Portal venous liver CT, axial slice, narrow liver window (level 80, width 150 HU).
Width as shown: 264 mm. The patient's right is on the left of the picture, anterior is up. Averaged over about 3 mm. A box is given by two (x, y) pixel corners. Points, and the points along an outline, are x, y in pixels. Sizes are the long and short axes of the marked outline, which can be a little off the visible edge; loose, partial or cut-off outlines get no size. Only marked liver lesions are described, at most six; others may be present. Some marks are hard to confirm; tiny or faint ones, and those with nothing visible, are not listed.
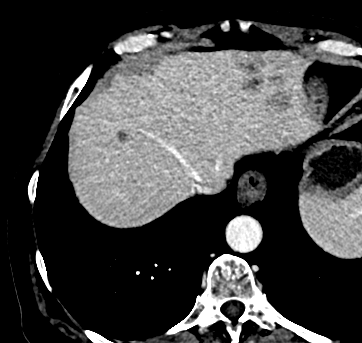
FINDINGS: Four marked liver lesions are seen on this slice. (1) Lobulated hypoattenuating lesion, 28 x 20 mm overall, in the left lobe, within (237, 54)-(265, 89). (2) 17 x 14 mm rounded hypoattenuating lesion in the left hepatic lobe, within (267, 90)-(289, 109). (3) 8 mm hypoattenuating focal lesion in the right hepatic lobe, within (117, 131)-(127, 141). (4) Hypoattenuating focal lesion, 6 mm, in the left hepatic lobe, within (273, 76)-(280, 81). Lesions 3 and 4 are too small to characterize. Lesion 1 is hypoattenuating to the liver parenchyma by about 20 HU (80 versus 100 HU). It could be a cluster of lesions or two adjacent lesions that have merged.
Summary: Multiple liver lesions in both lobes, up to 2.8 cm here. All are hypoattenuating to the liver.